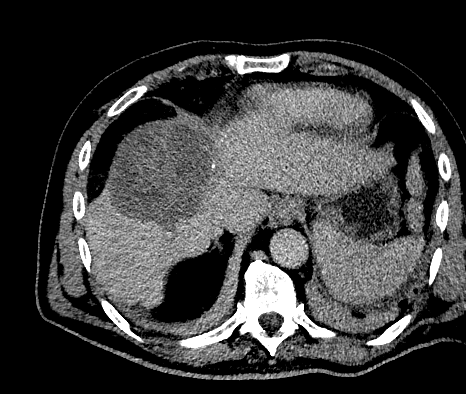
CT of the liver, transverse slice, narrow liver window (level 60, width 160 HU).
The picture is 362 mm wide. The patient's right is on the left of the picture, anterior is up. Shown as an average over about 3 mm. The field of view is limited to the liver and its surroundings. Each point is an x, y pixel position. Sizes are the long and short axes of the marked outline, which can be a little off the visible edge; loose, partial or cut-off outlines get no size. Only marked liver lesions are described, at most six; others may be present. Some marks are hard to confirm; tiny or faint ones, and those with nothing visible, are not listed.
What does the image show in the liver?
A hypoattenuating lesion is seen mostly in the right hepatic lobe; it measures about 94 x 80 mm on this slice.
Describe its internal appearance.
It measures about 40 HU against about 70 HU in the liver around it.